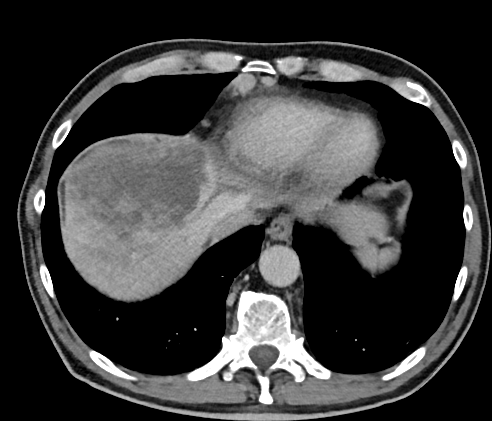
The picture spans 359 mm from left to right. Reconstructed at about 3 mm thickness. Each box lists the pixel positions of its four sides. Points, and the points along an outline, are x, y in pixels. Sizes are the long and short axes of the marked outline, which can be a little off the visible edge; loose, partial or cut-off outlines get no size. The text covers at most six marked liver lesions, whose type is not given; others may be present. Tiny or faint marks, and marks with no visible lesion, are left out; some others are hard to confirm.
Liver CT with intravenous contrast, portal venous phase, axial slice, abdominal window (level 60, width 360 HU).
FINDINGS: This slice shows a hypoattenuating, poorly enhancing mass mainly in the right lobe, about 10.3 x 7.0 cm. It is hypoattenuating to the liver parenchyma by about 45 HU (45 versus 90 HU). It lies within left=71, top=141, right=206, bottom=239.
Impression: Hypoattenuating, poorly enhancing mass mainly in the right lobe, 10.3 cm on this slice.